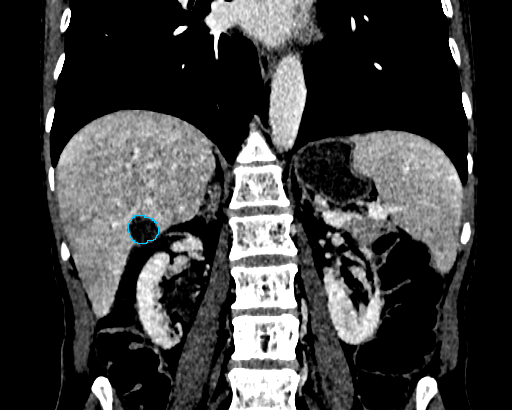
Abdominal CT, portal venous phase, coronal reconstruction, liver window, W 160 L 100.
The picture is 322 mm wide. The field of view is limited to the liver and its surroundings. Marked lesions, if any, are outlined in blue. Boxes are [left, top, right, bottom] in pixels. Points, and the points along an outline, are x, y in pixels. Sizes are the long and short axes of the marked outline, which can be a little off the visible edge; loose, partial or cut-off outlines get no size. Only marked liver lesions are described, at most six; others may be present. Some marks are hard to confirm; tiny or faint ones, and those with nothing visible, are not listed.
A round hypoattenuating lesion is seen in the right hepatic lobe; it measures about 1.9 x 1.7 cm on this plane. It is hypoattenuating to the liver parenchyma by about 95 HU (20 versus 115 HU). Its margin is well defined.